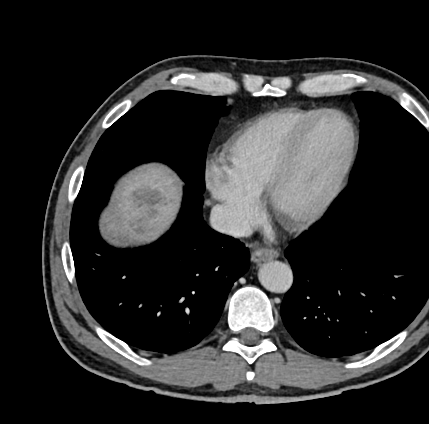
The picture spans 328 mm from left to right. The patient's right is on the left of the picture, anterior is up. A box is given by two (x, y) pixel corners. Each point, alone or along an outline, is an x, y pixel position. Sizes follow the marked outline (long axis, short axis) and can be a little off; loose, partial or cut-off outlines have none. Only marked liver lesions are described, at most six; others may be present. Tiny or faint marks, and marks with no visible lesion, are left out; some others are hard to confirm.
CT of the liver, portal venous phase, transverse slice, soft-tissue window.
There is a hypoattenuating lesion mainly in the right lobe. This slice passes near its upper end. It measures about 55 HU against about 80 HU in the liver around it. Position: (150, 202).